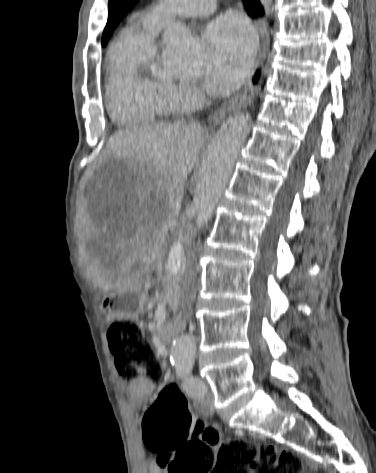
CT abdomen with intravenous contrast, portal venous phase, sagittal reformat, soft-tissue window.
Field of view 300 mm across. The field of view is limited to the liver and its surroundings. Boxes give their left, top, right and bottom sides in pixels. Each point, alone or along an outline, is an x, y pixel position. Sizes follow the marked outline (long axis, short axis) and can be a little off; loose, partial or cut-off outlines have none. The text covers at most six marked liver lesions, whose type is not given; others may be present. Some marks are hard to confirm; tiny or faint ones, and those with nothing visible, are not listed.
Description: This plane shows two marked areas that join into one lesion outside it. (1a) Large hypoattenuating, poorly enhancing part, mainly in the left lobe, at (127, 206). (1b) Hypoattenuating part, in the left liver lobe, at (135, 267). Part 1a's attenuation is about 45 HU; the adjacent liver is about 85 HU. Its outline is notched, as when neighboring lesions touch.